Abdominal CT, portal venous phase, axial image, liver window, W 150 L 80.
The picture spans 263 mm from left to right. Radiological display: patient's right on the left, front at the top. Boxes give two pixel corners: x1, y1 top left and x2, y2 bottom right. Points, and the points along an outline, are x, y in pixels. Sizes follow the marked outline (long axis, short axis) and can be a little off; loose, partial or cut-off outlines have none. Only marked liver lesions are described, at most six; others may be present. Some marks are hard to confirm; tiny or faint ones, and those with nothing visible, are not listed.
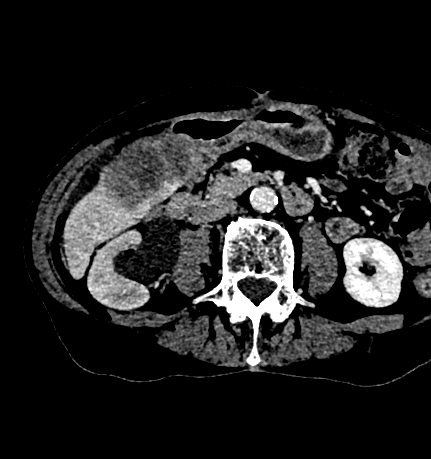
A poorly enhancing, hypoattenuating mass is seen mostly in the right hepatic lobe. This slice passes near its lower end. It is hypoattenuating to the liver parenchyma by about 35 HU (55 versus 90 HU). Position: (155, 166).